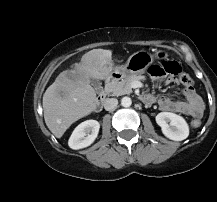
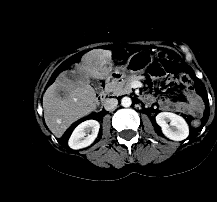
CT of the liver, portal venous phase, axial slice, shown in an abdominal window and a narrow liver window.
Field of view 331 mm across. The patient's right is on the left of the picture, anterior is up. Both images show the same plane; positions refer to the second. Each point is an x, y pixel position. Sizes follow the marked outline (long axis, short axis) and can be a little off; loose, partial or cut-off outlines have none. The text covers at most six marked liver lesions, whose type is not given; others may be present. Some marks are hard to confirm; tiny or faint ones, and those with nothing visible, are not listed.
A large hypoattenuating lesion is seen mostly in the right hepatic lobe. It is hypoattenuating to the liver parenchyma by about 20 HU (70 versus 90 HU). It may consist of adjoining lesions. Position: (76, 77).